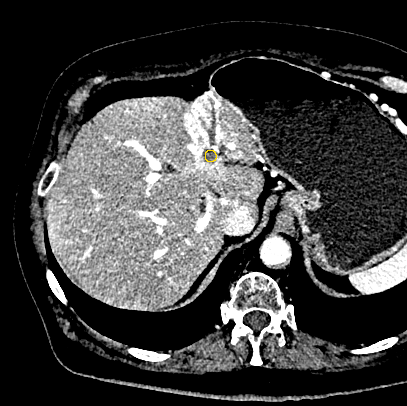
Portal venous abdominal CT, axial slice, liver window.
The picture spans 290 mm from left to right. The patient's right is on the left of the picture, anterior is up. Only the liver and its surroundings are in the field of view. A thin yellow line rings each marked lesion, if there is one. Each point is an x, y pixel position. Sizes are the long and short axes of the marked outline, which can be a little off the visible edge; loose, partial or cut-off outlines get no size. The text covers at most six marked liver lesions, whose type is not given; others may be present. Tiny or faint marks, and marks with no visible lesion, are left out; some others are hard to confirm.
A hypoattenuating focal lesion is seen in the liver; it measures about 0.8 cm on this slice.